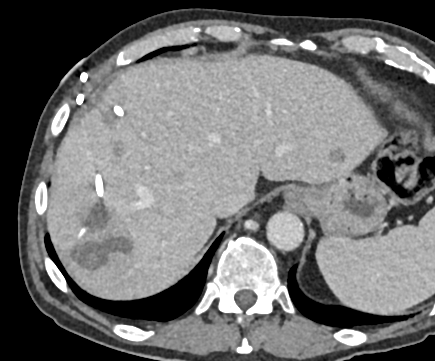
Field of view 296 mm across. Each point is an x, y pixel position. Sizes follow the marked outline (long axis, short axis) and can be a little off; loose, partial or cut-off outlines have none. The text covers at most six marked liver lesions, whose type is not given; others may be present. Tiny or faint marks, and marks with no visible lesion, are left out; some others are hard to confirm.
Portal venous abdominal CT, transverse slice, abdominal window (level 40, width 400 HU).
There are at least five marked areas on this slice; they are parts of at least four liver lesions. (1a) Lobulated hypoattenuating part in the right hepatic lobe, posteriorly, 46 by 38 mm overall, at (104, 241). (2) Rounded hypoattenuating focal lesion, 12 by 10 mm, in the left lobe, at (337, 155). (3) Hypoattenuating lesion, in the right hepatic lobe, toward the front, at (110, 118). It is larger on the slices below. (4) Oval hypoattenuating lesion in the right liver lobe, at (118, 146). This slice passes near its upper end. (1b) Hypoattenuating part, 6 mm, in the liver, at (178, 175). Part 1a measures about 35 HU against about 105 HU in the liver around it. It enhances only in part, measuring from about 15 to 90 HU. It could be a cluster of lesions or two adjacent lesions that have merged.